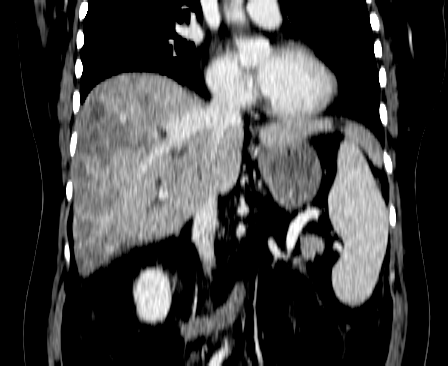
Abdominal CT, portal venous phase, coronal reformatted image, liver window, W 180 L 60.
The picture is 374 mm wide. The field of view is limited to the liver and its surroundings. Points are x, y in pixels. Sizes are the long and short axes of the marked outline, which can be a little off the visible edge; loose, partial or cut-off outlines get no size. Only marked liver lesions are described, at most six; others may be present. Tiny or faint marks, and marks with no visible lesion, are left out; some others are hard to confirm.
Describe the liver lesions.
There are at least five marked areas on this plane; they are parts of at least four liver lesions. (1a) Large hypoattenuating part, in the right lobe, at (121, 139). (2) Slightly hypoattenuating lesion in the right liver lobe, subcapsular, at (88, 256). This plane passes near its edge. (3) Poorly enhancing, hypoattenuating lesion in the liver, at (177, 153). (4) Mildly hypoattenuating lesion, in the right hepatic lobe, at (84, 232). (1b) 8 x 6 mm hypoattenuating part in the liver, at (161, 134).
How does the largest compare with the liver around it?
Part 1a is hypoattenuating to the liver parenchyma by about 25 HU (50 versus 75 HU). Its outline is notched, as when neighboring lesions touch.